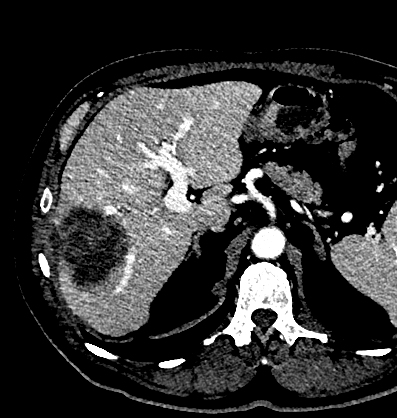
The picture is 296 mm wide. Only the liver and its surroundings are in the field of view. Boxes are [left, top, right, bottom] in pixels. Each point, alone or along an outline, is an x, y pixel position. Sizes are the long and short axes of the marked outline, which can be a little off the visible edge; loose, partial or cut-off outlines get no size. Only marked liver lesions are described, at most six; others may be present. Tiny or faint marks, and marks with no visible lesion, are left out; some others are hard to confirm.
Liver CT, axial image, narrow liver window (level 90, width 150 HU).
Findings: This slice shows a large hypoattenuating lesion in the right liver lobe. Its attenuation is about 35 HU; the adjacent liver is about 100 HU. Position: (90, 245).
Conclusion: Large hypoattenuating lesion in the right liver lobe.